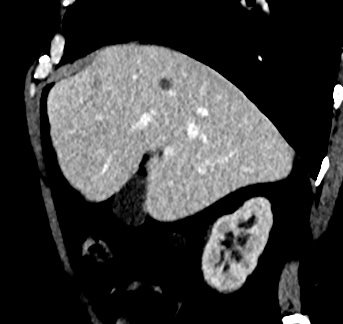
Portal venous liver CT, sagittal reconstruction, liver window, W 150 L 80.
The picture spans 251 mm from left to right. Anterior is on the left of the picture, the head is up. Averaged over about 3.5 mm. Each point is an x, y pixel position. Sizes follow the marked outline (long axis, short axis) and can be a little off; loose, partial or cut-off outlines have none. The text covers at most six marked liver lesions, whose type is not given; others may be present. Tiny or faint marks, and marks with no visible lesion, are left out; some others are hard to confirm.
Description: This plane shows two marked liver lesions. (1) Hypoattenuating, poorly enhancing lesion, 10 x 9 mm, in the liver, at (165, 83). (2) Hypoattenuating lesion in the liver, at (96, 83). Lesion 1's attenuation is about 50 HU; the adjacent liver is about 105 HU.
Impression: Two liver lesions on this plane.